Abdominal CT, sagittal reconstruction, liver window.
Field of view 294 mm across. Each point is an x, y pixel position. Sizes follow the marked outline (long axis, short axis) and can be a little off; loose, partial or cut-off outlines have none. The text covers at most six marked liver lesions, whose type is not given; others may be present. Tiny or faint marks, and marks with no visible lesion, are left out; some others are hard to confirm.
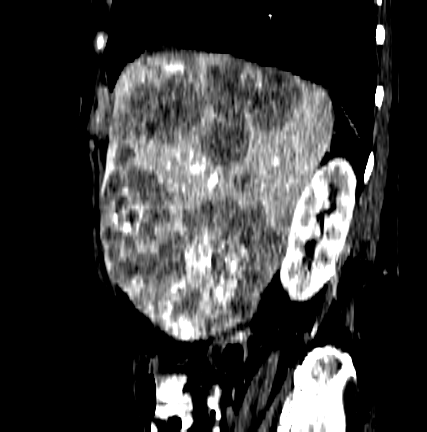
This plane shows two marked areas that join into one lesion outside it. (1a) Large heterogeneous part, in the liver, at (204, 279). (1b) Large lobulated hypoattenuating part, in the liver, subcapsular, at (164, 108). Part 1a's attenuation is heterogeneous, from about 70 to 175 HU. It may consist of adjoining lesions.